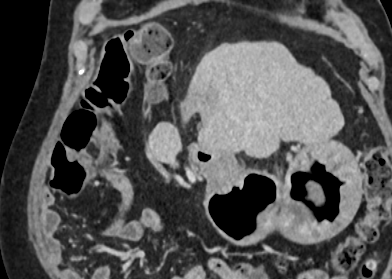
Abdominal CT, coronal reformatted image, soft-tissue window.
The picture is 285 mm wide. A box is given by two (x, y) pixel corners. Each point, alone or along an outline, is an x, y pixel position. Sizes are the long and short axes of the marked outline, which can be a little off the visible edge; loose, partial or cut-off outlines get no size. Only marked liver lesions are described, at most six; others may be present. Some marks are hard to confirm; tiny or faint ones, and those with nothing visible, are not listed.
On this image: There is a hypoattenuating focal lesion in the left lobe. Its attenuation is about 90 HU; the adjacent liver is about 115 HU. Location on the image: (208, 94).
Impression: Hypoattenuating focal lesion in the left lobe.